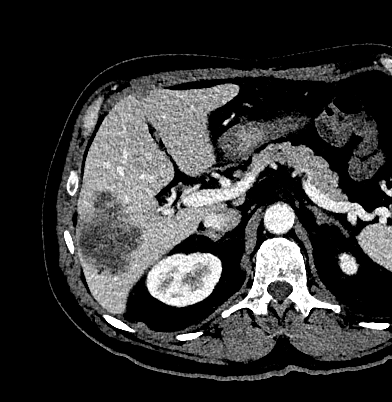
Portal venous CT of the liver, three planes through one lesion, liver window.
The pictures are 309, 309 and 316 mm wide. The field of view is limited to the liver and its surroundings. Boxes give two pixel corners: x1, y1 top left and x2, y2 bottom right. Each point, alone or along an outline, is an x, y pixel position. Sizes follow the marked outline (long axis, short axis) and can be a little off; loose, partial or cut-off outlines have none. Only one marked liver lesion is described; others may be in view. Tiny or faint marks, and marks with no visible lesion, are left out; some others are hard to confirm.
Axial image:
This slice shows a poorly enhancing, hypoattenuating lesion in the right lobe, about 6.7 x 5.2 cm. It is hypoattenuating to the liver parenchyma by about 65 HU (50 versus 115 HU). Position: x1=77 y1=191 x2=141 y2=274.
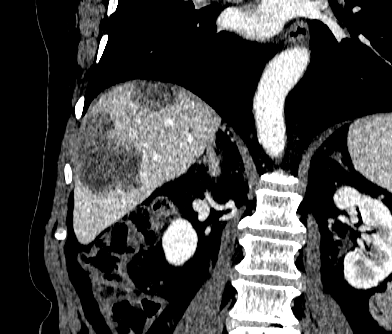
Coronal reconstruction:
7.0 x 5.3 cm. Its bounding box is x1=76 y1=111 x2=142 y2=193.
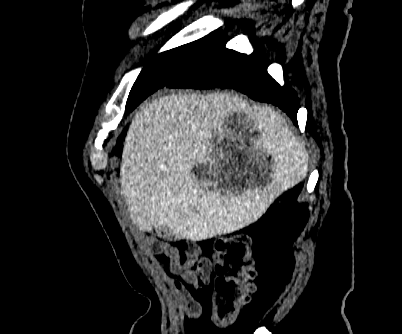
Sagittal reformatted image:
6.7 x 6.0 cm. Its bounding box is x1=191 y1=111 x2=273 y2=194.
Summary: The lesion is 5.3 x 6.8 x 6.6 cm in extent (transverse x anteroposterior x craniocaudal), about 90 mL.